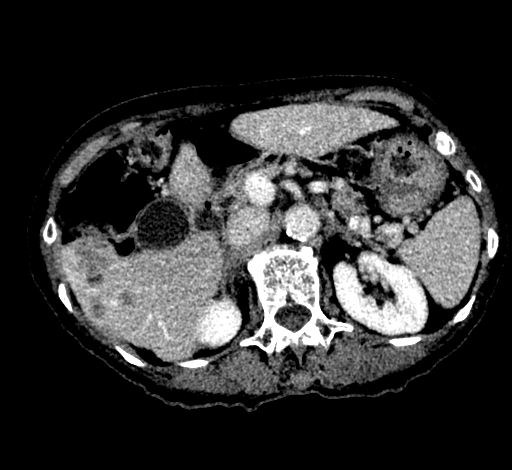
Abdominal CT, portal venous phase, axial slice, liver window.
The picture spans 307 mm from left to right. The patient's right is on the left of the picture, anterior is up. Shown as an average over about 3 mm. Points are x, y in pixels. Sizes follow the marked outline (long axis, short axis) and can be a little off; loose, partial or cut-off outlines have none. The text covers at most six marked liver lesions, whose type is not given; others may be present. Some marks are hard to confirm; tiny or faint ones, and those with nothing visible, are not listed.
FINDINGS: This slice shows three marked areas, which belong to two liver lesions. (1a) Oval hypoattenuating part in the right lobe, at (93, 258). This slice passes near its lower end. (1b) Hypoattenuating part, in the right lobe, at (127, 299). This slice passes near its lower end. (2) 9 mm hypoattenuating focal lesion in the right liver lobe, at (97, 309). Part 1a measures about 85 HU against about 115 HU in the liver around it.
Summary: Multiple liver lesions in the right lobe. All are hypoattenuating to the liver.